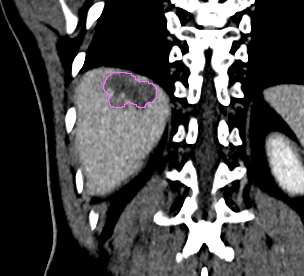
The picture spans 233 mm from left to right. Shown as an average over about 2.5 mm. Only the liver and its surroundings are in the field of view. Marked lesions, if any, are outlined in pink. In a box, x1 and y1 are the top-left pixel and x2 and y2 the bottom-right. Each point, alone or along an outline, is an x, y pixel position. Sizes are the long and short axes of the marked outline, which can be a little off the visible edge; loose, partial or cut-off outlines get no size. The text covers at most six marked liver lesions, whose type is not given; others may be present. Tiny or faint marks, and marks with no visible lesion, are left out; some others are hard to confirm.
Portal venous CT of the liver, coronal reconstruction, liver window.
FINDINGS: This plane shows a hypoattenuating mass in the right hepatic lobe, about 4.1 x 2.6 cm. It is hypoattenuating to the liver parenchyma by about 55 HU (60 versus 115 HU). It shows heterogeneous contrast enhancement, from about 45 to 95 HU.
IMPRESSION: Hypoattenuating mass in the right hepatic lobe, 4.1 cm on this plane.